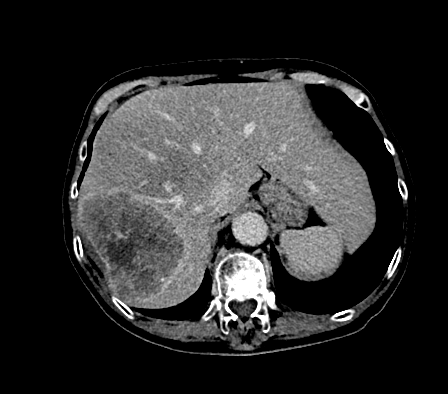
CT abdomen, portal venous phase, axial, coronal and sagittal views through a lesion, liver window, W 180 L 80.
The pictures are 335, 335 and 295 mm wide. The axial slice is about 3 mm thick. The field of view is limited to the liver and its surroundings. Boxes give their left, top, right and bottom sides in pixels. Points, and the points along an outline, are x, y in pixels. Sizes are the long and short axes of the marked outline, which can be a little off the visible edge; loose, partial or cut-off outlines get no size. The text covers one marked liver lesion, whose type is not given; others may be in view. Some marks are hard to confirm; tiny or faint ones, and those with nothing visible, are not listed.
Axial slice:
Poorly enhancing, hypoattenuating lesion in the right liver lobe, about 87 by 62 mm. It is hypoattenuating to the liver parenchyma by about 30 HU (55 versus 85 HU). Location on the image: left=82, top=193, right=182, bottom=300.
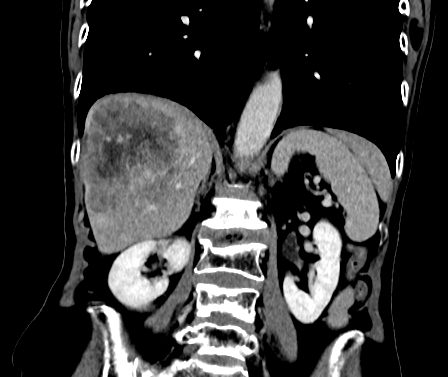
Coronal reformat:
91 by 76 mm. It lies within left=87, top=99, right=178, bottom=212.
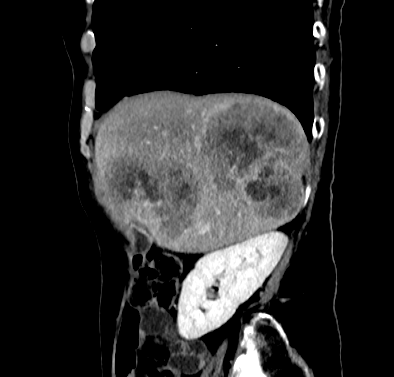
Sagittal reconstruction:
96 by 72 mm. Its bounding box is left=202, top=99, right=302, bottom=220.
IMPRESSION: The lesion has a longest axial diameter of 93 mm over all slices, spans 93 mm from top to bottom and holds about 230 mL.